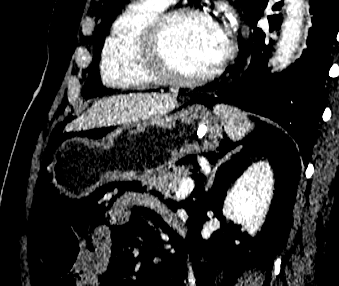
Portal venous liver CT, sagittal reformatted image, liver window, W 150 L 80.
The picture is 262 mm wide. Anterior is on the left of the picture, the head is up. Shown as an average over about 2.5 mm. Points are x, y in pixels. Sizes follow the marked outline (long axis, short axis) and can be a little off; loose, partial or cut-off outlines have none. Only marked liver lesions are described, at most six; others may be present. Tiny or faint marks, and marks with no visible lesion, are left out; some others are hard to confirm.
On this image: A hypoattenuating lesion is seen in the left liver lobe. It measures about 15 HU against about 85 HU in the liver around it. It is well circumscribed. Position: (182, 98).
Conclusion: Hypoattenuating lesion in the left liver lobe.